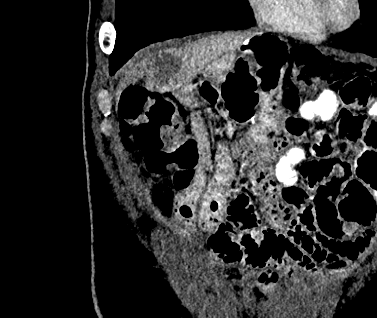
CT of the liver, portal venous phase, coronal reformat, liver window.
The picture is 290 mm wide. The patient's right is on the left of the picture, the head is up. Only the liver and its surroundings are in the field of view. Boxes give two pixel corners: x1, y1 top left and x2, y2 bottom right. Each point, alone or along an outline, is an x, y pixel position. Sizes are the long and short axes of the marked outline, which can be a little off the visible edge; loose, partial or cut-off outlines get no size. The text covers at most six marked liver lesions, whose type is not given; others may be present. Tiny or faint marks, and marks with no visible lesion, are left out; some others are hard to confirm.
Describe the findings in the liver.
This plane shows a hypoattenuating lesion in the liver.
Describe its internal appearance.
It measures about 70 HU against about 100 HU in the liver around it.
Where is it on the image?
Position: (161, 67).